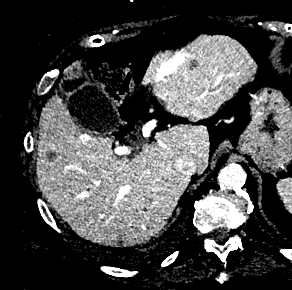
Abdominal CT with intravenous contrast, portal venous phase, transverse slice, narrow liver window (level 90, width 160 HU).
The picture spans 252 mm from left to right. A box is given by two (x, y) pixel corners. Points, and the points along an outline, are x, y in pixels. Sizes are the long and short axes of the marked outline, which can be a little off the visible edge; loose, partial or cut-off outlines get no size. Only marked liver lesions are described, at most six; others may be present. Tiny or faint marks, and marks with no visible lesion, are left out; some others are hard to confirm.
FINDINGS: This slice shows four marked liver lesions. (1) Poorly enhancing, hypoattenuating lesion, 10 by 8 mm, in the right lobe, within (46, 151)-(56, 160). (2) 9 mm hypoattenuating lesion in the left hepatic lobe, within (188, 59)-(197, 68). (3) Hypoattenuating lesion, in the right liver lobe, anteriorly, at (74, 70). (4) 4 mm hypoattenuating lesion in the right hepatic lobe, posteriorly, within (118, 240)-(122, 243). Lesion 4 is too small to characterize. Lesion 1's attenuation is about 55 HU; the adjacent liver is about 110 HU.
Summary: Multiple liver lesions in both lobes. All are hypoattenuating to the liver.